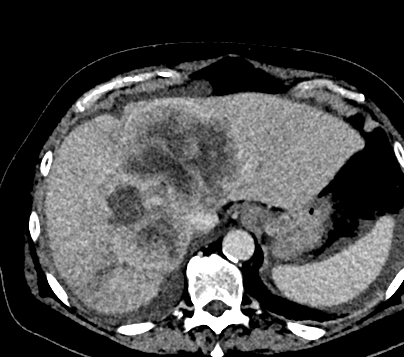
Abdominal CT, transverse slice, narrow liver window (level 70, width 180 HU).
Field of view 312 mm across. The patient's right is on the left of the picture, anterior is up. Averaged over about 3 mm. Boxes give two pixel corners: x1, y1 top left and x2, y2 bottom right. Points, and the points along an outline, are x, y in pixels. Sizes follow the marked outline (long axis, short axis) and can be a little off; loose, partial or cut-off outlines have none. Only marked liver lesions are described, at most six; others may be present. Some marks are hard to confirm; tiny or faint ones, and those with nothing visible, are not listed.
{"findings": "There is a lobulated hypoattenuating lesion in the liver, measuring about 124 by 86 mm overall.", "appearance": "It is hypoattenuating to the liver parenchyma by about 40 HU (50 versus 90 HU). It is heterogeneous, ranging from about 20 to 80 HU. Its outline is notched, as when neighboring lesions touch.", "position": "x1=105 y1=107 x2=237 y2=260.", "impression": "Lobulated hypoattenuating lesion in the liver, up to 12.4 cm here."}